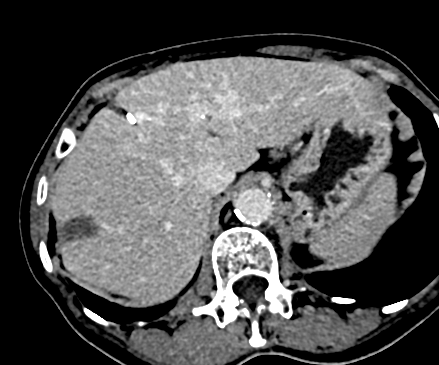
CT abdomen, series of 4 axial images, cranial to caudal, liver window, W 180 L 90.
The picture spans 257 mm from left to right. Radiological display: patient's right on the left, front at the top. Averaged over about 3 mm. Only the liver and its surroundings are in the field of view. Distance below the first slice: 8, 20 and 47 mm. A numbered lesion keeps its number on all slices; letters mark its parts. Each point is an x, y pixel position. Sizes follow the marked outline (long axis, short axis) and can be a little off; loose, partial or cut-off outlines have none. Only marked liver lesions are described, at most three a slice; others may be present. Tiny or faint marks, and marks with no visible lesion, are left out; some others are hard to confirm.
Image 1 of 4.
(1) There is an ovoid hypoattenuating focal lesion in the right liver lobe, measuring about 22 by 13 mm. Its attenuation is about 55 HU; the adjacent liver is about 105 HU.
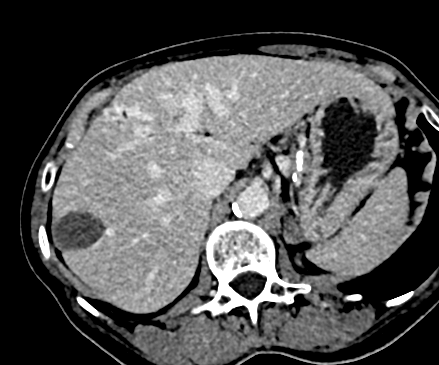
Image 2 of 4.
(1) Ovoid hypoattenuating focal lesion in the right hepatic lobe, about 29 by 22 mm. It measures about 50 HU against about 110 HU in the liver around it. It is well defined.
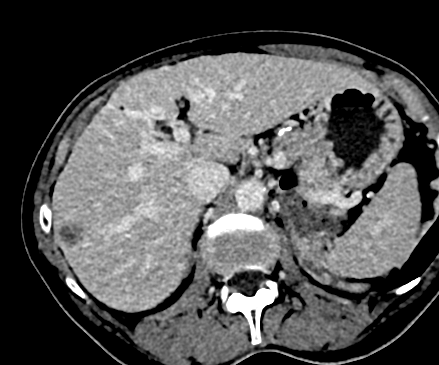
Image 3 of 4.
(1) There is a rounded hypoattenuating lesion in the right liver lobe. It is larger on the slices above. Its attenuation is about 65 HU; the adjacent liver is about 110 HU. It lies at (70, 234).
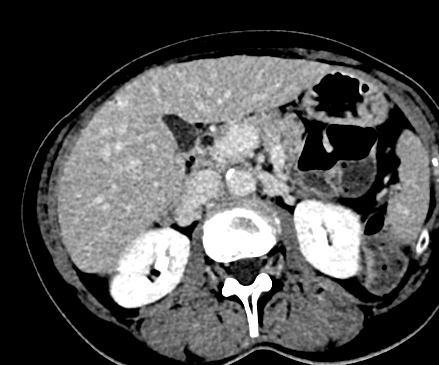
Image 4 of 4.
No liver lesion is outlined on this slice. Liver attenuation is about 115 HU.
Impression: One marked liver lesion is seen on these slices in the right lobe. It has a longest axial diameter of 29 mm over all slices, spans 26 mm from top to bottom and holds about 8.1 mL.